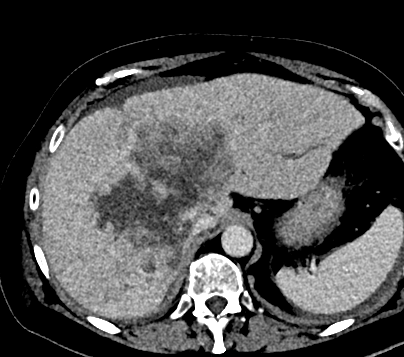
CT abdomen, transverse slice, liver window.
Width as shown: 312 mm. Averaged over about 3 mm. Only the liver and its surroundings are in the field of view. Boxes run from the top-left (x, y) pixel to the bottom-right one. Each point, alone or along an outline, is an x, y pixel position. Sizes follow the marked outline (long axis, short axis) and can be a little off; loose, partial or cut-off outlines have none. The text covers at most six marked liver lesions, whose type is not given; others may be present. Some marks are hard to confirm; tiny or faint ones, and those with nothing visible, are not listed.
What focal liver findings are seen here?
Lobulated hypoattenuating mass lesion in the liver, about 128 by 81 mm overall.
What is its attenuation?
It is hypoattenuating to the liver parenchyma by about 40 HU (50 versus 90 HU). Its attenuation is heterogeneous, from about 20 to 80 HU. It may consist of adjoining lesions.
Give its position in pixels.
Location on the image: (90, 121) to (233, 272).